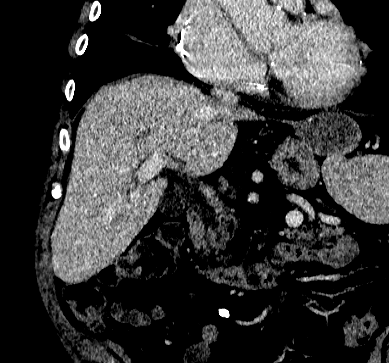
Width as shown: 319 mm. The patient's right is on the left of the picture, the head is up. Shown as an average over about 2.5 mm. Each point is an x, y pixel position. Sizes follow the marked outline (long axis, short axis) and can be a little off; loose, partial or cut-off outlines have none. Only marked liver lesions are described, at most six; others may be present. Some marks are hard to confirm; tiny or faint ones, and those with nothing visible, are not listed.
CT of the upper abdomen, coronal reformat, liver window.
Hypoattenuating lesion in the left lobe, about 54 by 35 mm. It is hypoattenuating to the liver parenchyma by about 30 HU (50 versus 80 HU).